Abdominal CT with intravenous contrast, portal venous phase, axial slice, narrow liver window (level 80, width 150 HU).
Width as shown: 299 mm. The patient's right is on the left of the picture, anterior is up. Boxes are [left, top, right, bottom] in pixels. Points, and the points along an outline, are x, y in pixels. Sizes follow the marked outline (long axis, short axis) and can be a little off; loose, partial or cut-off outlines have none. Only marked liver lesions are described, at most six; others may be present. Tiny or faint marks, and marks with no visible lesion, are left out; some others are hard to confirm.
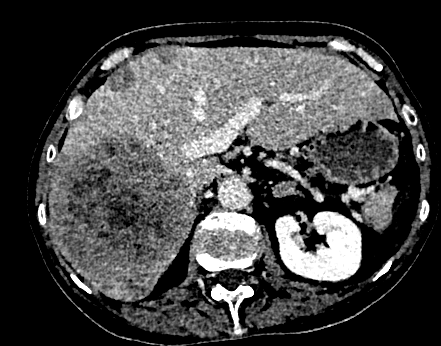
Findings: This slice shows at least four marked areas, which belong to at least two liver lesions. (1a) Hypoattenuating part, 102 by 86 mm, mostly in the right hepatic lobe, within [56, 137, 187, 285]. (1b) 18 by 16 mm rounded hypoattenuating part in the liver, within [108, 67, 133, 92]. (1c) Hypoattenuating part in the right hepatic lobe, toward the back, at (135, 284). (2) Hypoattenuating lesion, 12 by 10 mm, in the left hepatic lobe, within [159, 49, 175, 62]. Part 1a measures about 55 HU against about 85 HU in the liver around it.
Summary: Multiple liver lesions in both lobes, up to 10.2 cm here. All are hypoattenuating to the liver.